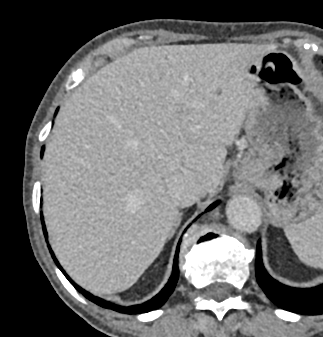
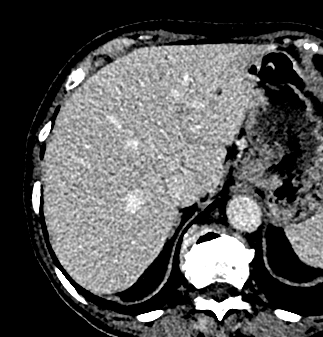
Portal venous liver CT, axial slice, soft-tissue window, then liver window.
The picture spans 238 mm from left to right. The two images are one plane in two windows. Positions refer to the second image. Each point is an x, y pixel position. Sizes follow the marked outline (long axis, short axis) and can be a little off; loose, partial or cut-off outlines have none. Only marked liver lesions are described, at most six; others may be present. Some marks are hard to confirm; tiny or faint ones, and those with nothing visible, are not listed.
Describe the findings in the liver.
A hypoattenuating lesion is seen in the left hepatic lobe; it measures about 4 mm on this slice. At this size it is too small to characterize.
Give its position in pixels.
It lies at (218, 92).